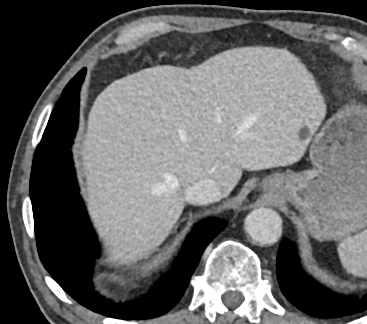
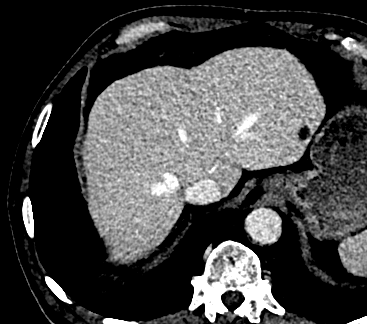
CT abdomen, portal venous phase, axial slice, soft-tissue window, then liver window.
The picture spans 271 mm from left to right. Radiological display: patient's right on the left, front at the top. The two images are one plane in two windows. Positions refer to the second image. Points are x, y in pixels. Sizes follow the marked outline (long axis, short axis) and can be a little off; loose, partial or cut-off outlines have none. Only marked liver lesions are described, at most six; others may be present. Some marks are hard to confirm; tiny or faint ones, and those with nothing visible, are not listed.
Findings: This slice shows an oval hypoattenuating focal lesion in the left liver lobe, about 11 x 8 mm. It measures about 5 HU against about 110 HU in the liver around it. Its margin is well defined. Location on the image: (304, 132).
Summary: Oval hypoattenuating focal lesion in the left liver lobe, up to 1.1 cm here.